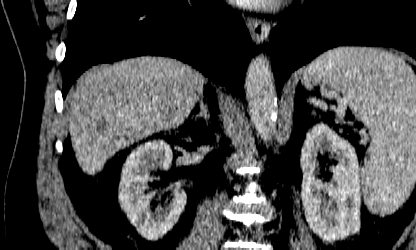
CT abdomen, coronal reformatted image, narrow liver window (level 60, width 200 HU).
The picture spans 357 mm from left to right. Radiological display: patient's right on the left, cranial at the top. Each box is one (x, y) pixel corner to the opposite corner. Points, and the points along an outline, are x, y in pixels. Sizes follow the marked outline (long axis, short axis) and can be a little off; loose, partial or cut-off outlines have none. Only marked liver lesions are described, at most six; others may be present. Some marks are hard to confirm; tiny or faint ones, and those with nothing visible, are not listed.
- Findings: Oval hypoattenuating focal lesion in the right lobe, about 10 x 8 mm.
- Appearance: It measures about 35 HU against about 70 HU in the liver around it.
- Position: Its edge follows 100,121 105,121 106,127 104,128 104,130 97,130 97,124 99,124.
- Impression: Oval hypoattenuating focal lesion in the right lobe, up to 1.0 cm here.